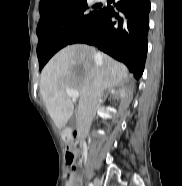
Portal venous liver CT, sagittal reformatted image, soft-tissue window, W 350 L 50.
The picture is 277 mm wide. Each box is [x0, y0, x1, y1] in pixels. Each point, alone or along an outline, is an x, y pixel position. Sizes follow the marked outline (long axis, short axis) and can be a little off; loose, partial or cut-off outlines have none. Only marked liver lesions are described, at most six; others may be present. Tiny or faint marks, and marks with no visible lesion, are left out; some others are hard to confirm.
Findings: This plane shows at least two marked liver lesions. (1) Hypoattenuating lesion, 73 by 54 mm, in the liver, outline 74,50 88,51 89,53 91,53 95,64 93,72 94,80 90,86 85,86 81,88 65,87 62,88 61,90 58,87 58,80 59,77 66,69 66,64 68,62 69,55. (2) Hypoattenuating lesion, in the liver, at (51, 94). This plane passes near its edge. Lesion 1 is hypoattenuating to the liver parenchyma by about 30 HU (80 versus 110 HU).
Summary: Multiple liver lesions, up to 7.3 cm here.